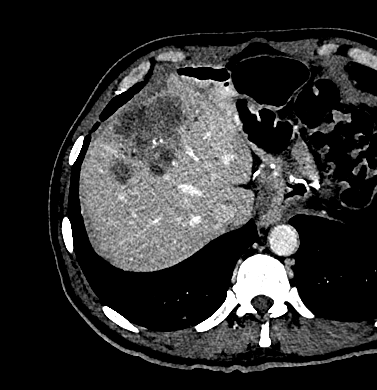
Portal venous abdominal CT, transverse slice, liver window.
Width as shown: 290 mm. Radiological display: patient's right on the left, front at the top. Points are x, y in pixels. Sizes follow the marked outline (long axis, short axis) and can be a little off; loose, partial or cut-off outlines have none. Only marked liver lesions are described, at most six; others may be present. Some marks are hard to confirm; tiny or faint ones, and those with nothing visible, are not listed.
{"findings": "This slice shows two marked areas that join into one lesion outside it. (1a) Rounded hypoattenuating part, 62 x 53 mm, mainly in the right lobe, at (148, 131). (1b) 19 x 18 mm rounded hypoattenuating part in the right liver lobe, at (122, 170).", "appearance": "Part 1a measures about 65 HU against about 115 HU in the liver around it."}